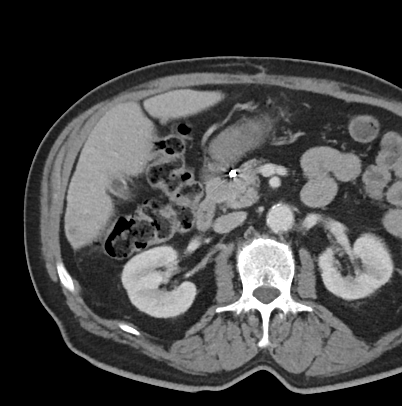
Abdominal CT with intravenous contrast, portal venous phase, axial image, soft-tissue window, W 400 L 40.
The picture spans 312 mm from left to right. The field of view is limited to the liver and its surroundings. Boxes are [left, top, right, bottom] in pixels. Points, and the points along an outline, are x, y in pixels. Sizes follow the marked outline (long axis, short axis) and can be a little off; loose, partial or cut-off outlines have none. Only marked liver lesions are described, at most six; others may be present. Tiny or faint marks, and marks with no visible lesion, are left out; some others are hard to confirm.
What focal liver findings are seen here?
There is a hypoattenuating focal lesion in the right liver lobe. This slice passes near its lower end.
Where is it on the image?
It lies at (73, 232).